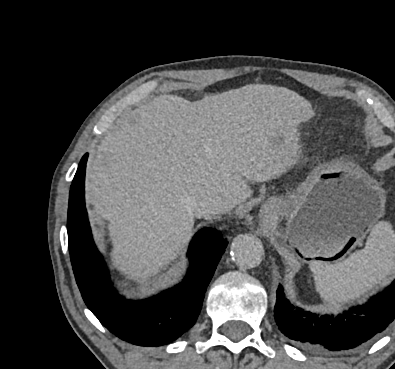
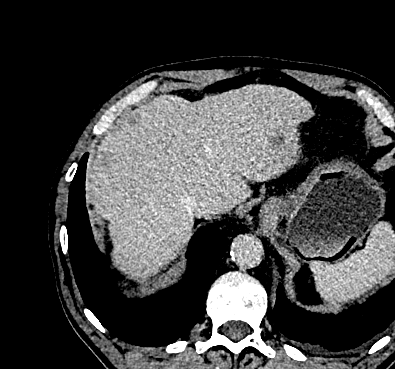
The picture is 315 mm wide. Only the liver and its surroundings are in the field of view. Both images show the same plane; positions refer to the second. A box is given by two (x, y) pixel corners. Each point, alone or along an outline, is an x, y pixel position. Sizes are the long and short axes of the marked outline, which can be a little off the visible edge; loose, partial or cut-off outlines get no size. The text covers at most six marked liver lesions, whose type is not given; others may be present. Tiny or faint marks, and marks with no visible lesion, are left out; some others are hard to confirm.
CT abdomen, axial image, soft-tissue window, then liver window.
FINDINGS: At least two marked liver lesions are seen on this slice. (1) 13 by 10 mm ovoid hypoattenuating focal lesion in the left hepatic lobe, within (269, 136)-(284, 147). (2) 10 by 9 mm rounded hypoattenuating focal lesion in the liver, within (128, 114)-(139, 125). Lesion 1 measures about 45 HU against about 70 HU in the liver around it.
Conclusion: Multiple liver lesions, up to 1.3 cm here.